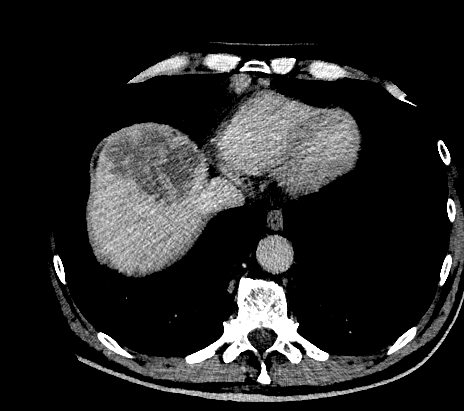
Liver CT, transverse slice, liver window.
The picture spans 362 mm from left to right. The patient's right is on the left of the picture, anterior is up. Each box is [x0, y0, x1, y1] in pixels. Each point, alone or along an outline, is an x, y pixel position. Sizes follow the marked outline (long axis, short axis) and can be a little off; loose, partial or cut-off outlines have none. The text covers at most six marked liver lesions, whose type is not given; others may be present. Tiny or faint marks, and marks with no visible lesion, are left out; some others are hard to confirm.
{"findings": "A large ovoid hypoattenuating mass is seen mostly in the right hepatic lobe. It is larger on the slices below.", "appearance": "It is hypoattenuating to the liver parenchyma by about 30 HU (55 versus 85 HU).", "position": "(163, 167).", "impression": "Large ovoid hypoattenuating mass mostly in the right hepatic lobe on this slice."}